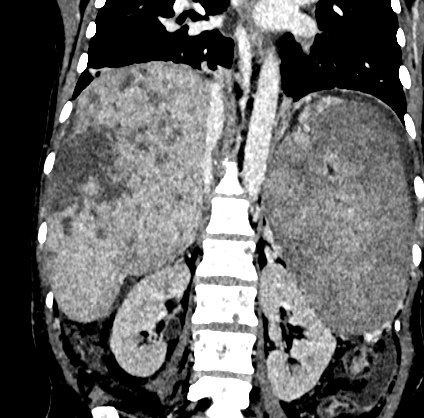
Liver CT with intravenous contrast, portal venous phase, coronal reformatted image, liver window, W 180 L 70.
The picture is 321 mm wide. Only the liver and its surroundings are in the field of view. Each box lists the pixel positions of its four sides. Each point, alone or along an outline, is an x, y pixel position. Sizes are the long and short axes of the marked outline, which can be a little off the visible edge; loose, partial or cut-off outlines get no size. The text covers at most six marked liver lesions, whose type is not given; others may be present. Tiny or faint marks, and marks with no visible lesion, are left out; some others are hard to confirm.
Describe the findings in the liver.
This plane shows at least nine marked areas, which belong to at least four liver lesions. (1a) Large hypoattenuating part in the right lobe, at (95, 168). (1b) Poorly enhancing, hypoattenuating part in the right hepatic lobe, at (129, 80). (1c) Poorly enhancing, hypoattenuating part, 1.6 x 1.0 cm, in the right hepatic lobe, outline (65, 216) (73, 216) (72, 233) (70, 235) (66, 235) (64, 233) (61, 225) (61, 220). (1d) Rounded hypoattenuating, poorly enhancing part, 1.3 x 1.1 cm, in the right liver lobe, outline (157, 150) (166, 153) (168, 156) (168, 159) (164, 163) (159, 165) (155, 165) (153, 163) (154, 156). (1e) 1.2 x 1.0 cm round poorly enhancing, hypoattenuating part in the right lobe, outline (90, 91) (94, 91) (98, 94) (99, 102) (97, 105) (90, 105) (88, 103) (87, 94). (2) Hypoattenuating focal lesion, 0.9 x 0.7 cm, in the right lobe, outline (47, 249) (53, 249) (56, 253) (54, 258) (50, 258) (49, 256) (45, 255) (45, 251).
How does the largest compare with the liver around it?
Part 1a's attenuation is about 50 HU; the adjacent liver is about 95 HU. It enhances only in part, measuring from about 30 to 95 HU. It could be a cluster of lesions or two adjacent lesions that have merged.